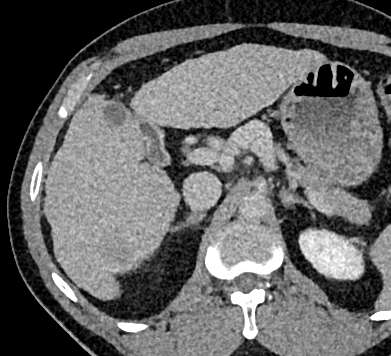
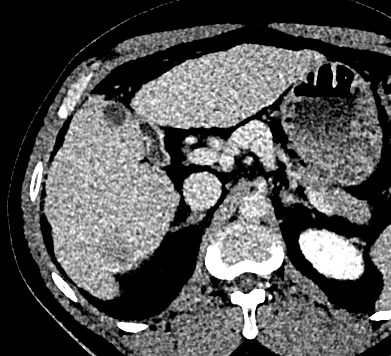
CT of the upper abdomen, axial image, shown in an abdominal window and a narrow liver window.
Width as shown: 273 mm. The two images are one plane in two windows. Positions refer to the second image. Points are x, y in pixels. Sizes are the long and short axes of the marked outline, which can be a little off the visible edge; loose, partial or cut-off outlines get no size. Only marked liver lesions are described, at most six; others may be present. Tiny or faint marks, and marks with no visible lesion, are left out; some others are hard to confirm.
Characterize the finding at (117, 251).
Mildly hypoattenuating lesion in the right liver lobe, posteriorly, about 30 by 27 mm. Its attenuation is about 80 HU; the adjacent liver is about 95 HU.
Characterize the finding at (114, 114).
Hypoattenuating focal lesion in the right hepatic lobe, anteriorly, subcapsular, about 17 by 17 mm. It is hypoattenuating to the liver parenchyma by about 55 HU (35 versus 90 HU). It is well circumscribed.